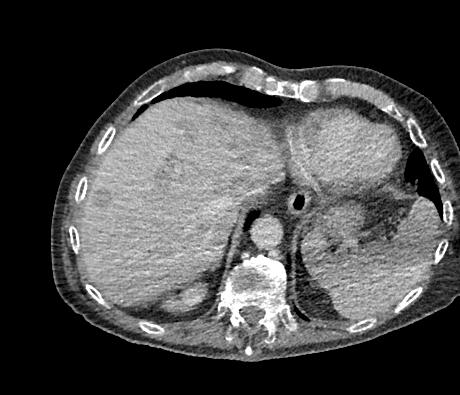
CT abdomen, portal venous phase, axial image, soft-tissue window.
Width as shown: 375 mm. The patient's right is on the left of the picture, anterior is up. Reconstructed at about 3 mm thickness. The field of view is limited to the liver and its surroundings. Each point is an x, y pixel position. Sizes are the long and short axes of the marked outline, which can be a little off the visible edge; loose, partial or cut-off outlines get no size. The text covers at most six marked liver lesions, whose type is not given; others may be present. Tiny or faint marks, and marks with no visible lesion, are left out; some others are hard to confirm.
This slice shows four marked liver lesions. (1) Hypoattenuating mass lesion, in the left lobe, at (251, 139). (2) Rounded hypoattenuating focal lesion, 18 by 16 mm, in the right hepatic lobe, at (102, 198). (3) Hypoattenuating lesion in the liver, at (191, 129). (4) Hypoattenuating lesion in the right lobe, at (162, 179). Lesion 1 is hypoattenuating to the liver parenchyma by about 20 HU (85 versus 105 HU).